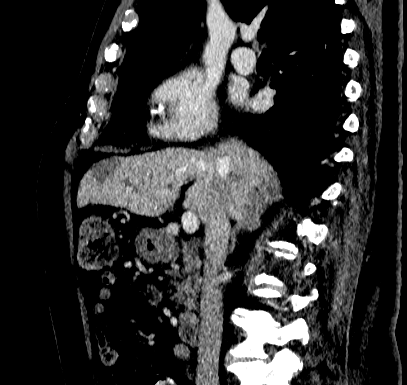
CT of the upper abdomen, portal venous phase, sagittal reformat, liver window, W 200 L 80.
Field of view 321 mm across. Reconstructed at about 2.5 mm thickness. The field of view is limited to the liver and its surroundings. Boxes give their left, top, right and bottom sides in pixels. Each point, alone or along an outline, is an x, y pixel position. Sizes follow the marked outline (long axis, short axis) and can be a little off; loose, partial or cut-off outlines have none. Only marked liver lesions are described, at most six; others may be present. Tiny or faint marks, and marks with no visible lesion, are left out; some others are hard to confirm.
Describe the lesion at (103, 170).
Oval hypoattenuating, poorly enhancing lesion in the left hepatic lobe, about 25 x 17 mm. It measures about 55 HU against about 95 HU in the liver around it.
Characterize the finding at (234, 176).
Hypoattenuating lesion in the liver, about 10 x 8 mm. It is hypoattenuating to the liver parenchyma by about 25 HU (65 versus 90 HU).
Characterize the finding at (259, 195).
Hypoattenuating mass lesion in the liver, abutting the liver capsule. Only its margin lies in this plane. It measures about 65 HU against about 90 HU in the liver around it.